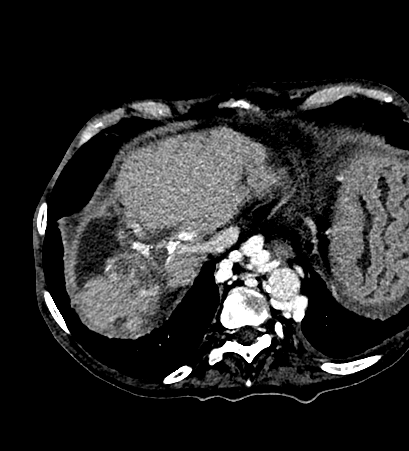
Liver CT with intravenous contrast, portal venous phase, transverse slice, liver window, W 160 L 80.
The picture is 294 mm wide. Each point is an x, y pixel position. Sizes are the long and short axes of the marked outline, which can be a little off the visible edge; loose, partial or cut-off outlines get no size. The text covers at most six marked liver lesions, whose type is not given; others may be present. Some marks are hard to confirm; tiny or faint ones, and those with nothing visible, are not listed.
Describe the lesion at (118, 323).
Oval hypoattenuating, poorly enhancing focal lesion in the right liver lobe, posteriorly, about 1.0 x 0.7 cm. It is hypoattenuating to the liver parenchyma by about 40 HU (45 versus 85 HU).
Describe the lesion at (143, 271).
Hypoattenuating mass lesion in the right lobe. Its attenuation is about 65 HU; the adjacent liver is about 85 HU.